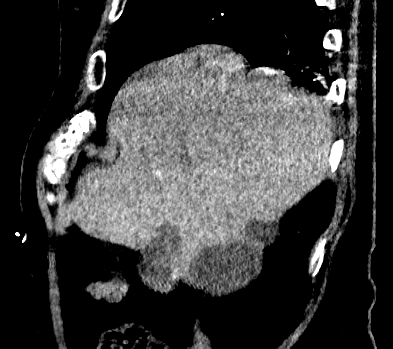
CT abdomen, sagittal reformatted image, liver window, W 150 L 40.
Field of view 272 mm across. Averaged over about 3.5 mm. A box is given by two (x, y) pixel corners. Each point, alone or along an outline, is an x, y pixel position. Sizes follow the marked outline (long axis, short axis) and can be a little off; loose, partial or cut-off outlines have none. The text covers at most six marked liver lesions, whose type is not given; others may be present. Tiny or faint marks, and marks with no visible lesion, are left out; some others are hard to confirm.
Two focal liver lesions are marked on this plane. (1) Hypoattenuating focal lesion, 69 by 37 mm overall, in the right liver lobe, outline (251, 220) (273, 221) (277, 227) (276, 235) (269, 241) (251, 240) (252, 252) (259, 257) (259, 272) (233, 293) (214, 294) (206, 287) (200, 287) (194, 280) (197, 271) (192, 265) (196, 253) (212, 244) (249, 243) (245, 229). (2) 8 by 6 mm hypoattenuating focal lesion in the right hepatic lobe, within (195, 56)-(202, 67). At this size, lesion 2 is too small to characterize. Lesion 1 is hypoattenuating to the liver parenchyma by about 40 HU (15 versus 55 HU). It could be a cluster of lesions or two adjacent lesions that have merged.